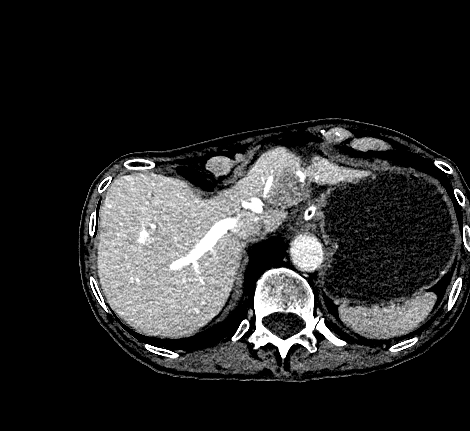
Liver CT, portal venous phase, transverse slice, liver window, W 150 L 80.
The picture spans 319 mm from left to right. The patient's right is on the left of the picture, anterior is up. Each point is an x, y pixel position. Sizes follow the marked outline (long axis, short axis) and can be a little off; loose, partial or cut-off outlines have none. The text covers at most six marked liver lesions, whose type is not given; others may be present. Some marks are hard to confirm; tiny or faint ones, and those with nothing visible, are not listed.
- Findings: A round hypoattenuating focal lesion is seen in the liver; it measures about 27 by 24 mm on this slice.
- Appearance: It is hypoattenuating to the liver parenchyma by about 25 HU (85 versus 110 HU).
- Impression: Round hypoattenuating focal lesion in the liver, up to 2.7 cm here.